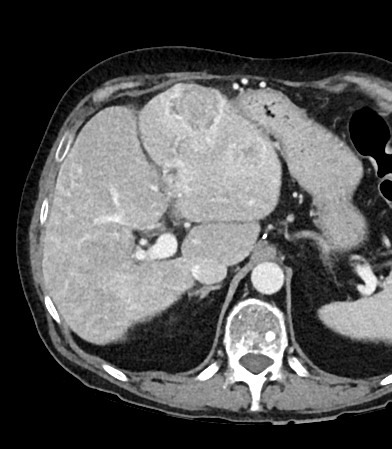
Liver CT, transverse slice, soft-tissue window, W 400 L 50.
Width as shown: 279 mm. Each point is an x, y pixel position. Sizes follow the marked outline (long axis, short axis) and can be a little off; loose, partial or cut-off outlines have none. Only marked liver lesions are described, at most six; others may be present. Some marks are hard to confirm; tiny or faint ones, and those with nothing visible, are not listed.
Three marked liver lesions are seen on this slice. (1) Hypoattenuating mass, 36 by 29 mm, in the left liver lobe, subcapsular, at (199, 106). (2) Hypoattenuating lesion, in the left liver lobe, at (249, 154). This slice passes near its lower end. (3) Hypoattenuating focal lesion in the liver, at (173, 171). This slice passes near its upper end. Lesion 1 is hypoattenuating to the liver parenchyma by about 25 HU (125 versus 150 HU).